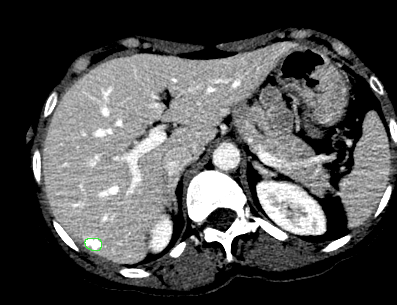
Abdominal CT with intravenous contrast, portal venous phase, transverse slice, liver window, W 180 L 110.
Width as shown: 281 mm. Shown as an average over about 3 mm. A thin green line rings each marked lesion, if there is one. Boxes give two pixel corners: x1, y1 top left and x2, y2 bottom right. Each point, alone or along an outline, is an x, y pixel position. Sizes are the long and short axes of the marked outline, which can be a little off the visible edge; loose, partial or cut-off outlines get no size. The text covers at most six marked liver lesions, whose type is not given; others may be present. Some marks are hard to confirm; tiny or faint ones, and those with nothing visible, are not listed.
FINDINGS: A markedly hyperattenuating lesion is seen in the right hepatic lobe, posteriorly; it measures about 1.1 x 0.8 cm on this slice. It contains markedly hyperattenuating material (over 1000 HU) at (95, 244).
IMPRESSION: Markedly hyperattenuating lesion in the right hepatic lobe, up to 1.1 cm here.